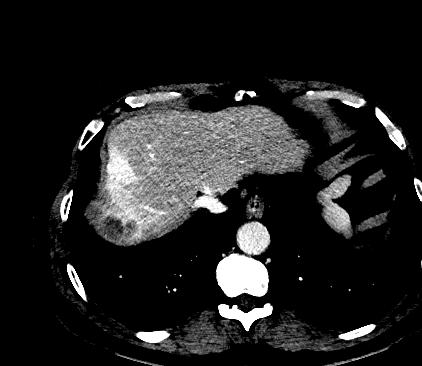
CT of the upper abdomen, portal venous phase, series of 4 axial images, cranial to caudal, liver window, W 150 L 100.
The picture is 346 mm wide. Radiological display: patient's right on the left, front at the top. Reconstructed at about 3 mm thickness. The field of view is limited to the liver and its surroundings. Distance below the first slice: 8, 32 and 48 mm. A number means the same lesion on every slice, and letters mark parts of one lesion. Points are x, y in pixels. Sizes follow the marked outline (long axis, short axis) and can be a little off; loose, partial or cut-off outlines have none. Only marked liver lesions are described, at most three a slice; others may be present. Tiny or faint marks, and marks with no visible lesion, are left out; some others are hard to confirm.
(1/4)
(1) A hypoattenuating mass is seen in the liver, abutting the liver capsule; it measures about 44 by 19 mm overall on this slice. Its attenuation is about 65 HU; the adjacent liver is about 120 HU. It could be a cluster of lesions or two adjacent lesions that have merged.
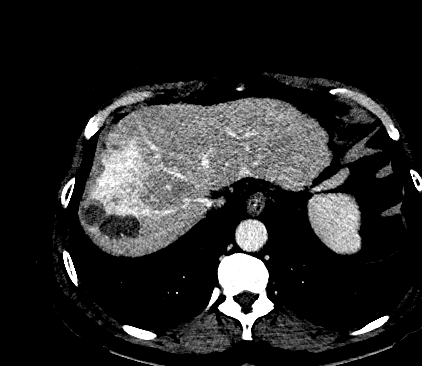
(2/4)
(1) A lobulated hypoattenuating, poorly enhancing mass is seen in the liver; it measures about 52 by 21 mm overall on this slice. Its attenuation is about 50 HU; the adjacent liver is about 110 HU. It may consist of adjoining lesions.
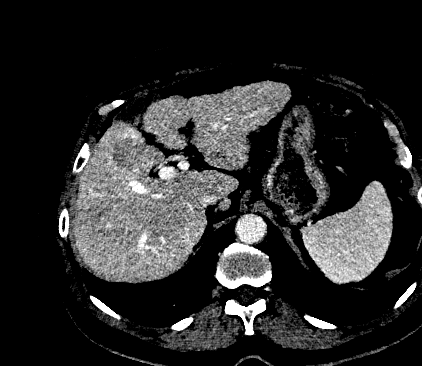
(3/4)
(2) This slice shows a hypoattenuating lesion in the liver, about 26 by 24 mm. It measures about 95 HU against about 115 HU in the liver around it.
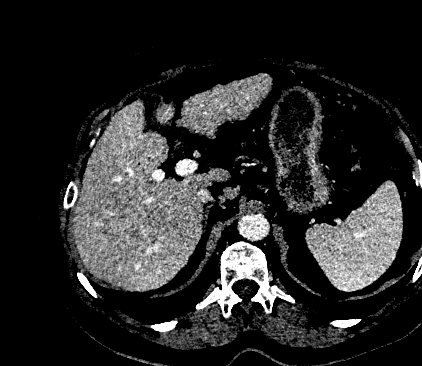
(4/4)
(3) A hypoattenuating lesion is seen in the liver; it measures about 9 mm on this slice. Position: (135, 233).
Summary: These slices show three marked liver lesions. The largest spans 50 mm transverse, 35 mm anteroposterior and 32 mm craniocaudal, volume about 16 mL.